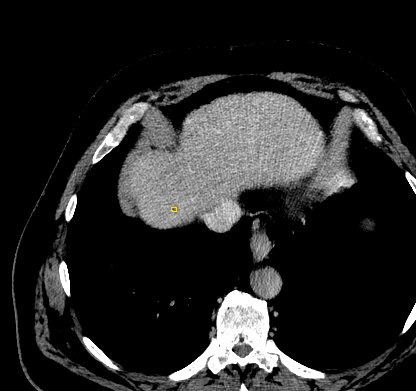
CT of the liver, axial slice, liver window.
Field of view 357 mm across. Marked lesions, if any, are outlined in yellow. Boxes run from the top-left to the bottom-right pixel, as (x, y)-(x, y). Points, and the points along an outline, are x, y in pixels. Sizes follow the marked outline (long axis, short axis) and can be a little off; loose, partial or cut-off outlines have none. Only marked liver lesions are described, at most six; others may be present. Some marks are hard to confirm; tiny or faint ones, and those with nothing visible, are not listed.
FINDINGS: This slice shows a hypoattenuating focal lesion in the liver, about 4 mm. It is too small to characterize.
IMPRESSION: Hypoattenuating focal lesion in the liver, up to 4 mm here.